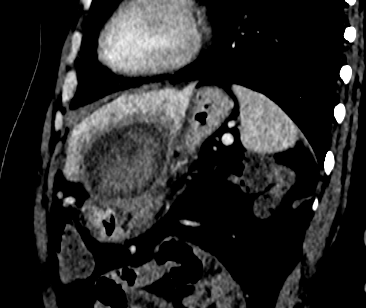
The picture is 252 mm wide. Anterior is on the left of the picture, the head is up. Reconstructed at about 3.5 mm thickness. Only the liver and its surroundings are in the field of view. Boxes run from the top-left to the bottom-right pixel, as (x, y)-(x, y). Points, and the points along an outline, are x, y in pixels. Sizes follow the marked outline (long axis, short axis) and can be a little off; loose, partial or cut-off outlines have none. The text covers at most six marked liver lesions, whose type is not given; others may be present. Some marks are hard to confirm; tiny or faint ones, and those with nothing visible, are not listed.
Liver CT, portal venous phase, sagittal reconstruction, liver window, W 160 L 90.
Description: Large poorly enhancing, hypoattenuating lesion in the left hepatic lobe. It is hypoattenuating to the liver parenchyma by about 55 HU (55 versus 110 HU). Location on the image: (116, 163).
IMPRESSION: Large poorly enhancing, hypoattenuating lesion in the left hepatic lobe on this plane.